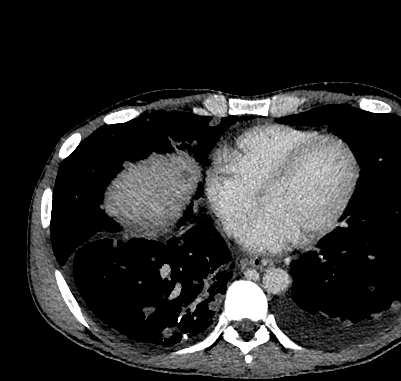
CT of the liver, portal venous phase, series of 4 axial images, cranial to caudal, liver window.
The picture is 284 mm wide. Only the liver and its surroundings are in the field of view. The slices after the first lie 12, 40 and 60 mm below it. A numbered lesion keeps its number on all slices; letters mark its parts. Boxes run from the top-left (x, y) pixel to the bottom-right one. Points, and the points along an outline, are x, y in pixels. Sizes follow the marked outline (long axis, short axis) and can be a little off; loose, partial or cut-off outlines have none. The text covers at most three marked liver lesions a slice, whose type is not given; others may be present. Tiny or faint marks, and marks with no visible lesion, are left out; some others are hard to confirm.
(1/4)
(1) This slice shows a hypoattenuating lesion in the liver. It is larger on the slices below. Location on the image: (185, 174).
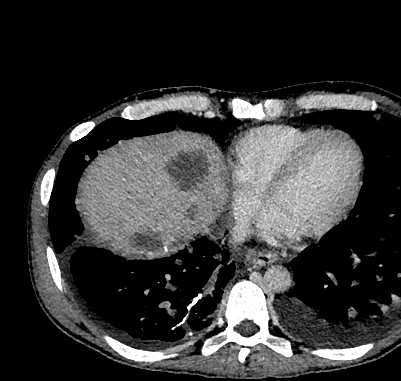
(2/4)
This slice shows three marked areas that join into one lesion outside it. (1a) Hypoattenuating, poorly enhancing part, in the liver, at (188, 170). It is larger on the slices below. (1b) Ovoid poorly enhancing, hypoattenuating part, in the right hepatic lobe, toward the back, at (148, 241). It is larger on the slices below. (1c) Round hypoattenuating part in the liver, at (193, 212). It is larger on the slices below. Part 1a is hypoattenuating to the liver parenchyma by about 45 HU (35 versus 80 HU).
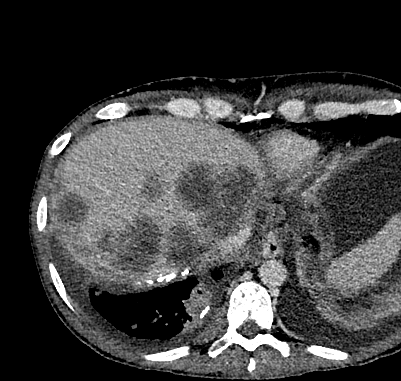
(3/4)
There are three marked areas on this slice; they are parts of two liver lesions. (1a) Large poorly enhancing, hypoattenuating part, in the liver, at (223, 199). (2) 2.5 x 2.4 cm poorly enhancing, hypoattenuating focal lesion in the right liver lobe, within (54, 193) to (88, 226). (1b) 1.8 x 1.4 cm hypoattenuating, poorly enhancing part in the right lobe, within (142, 174) to (162, 199). Part 1a's attenuation is about 40 HU; the adjacent liver is about 80 HU. Its outline is notched, as when neighboring lesions touch.
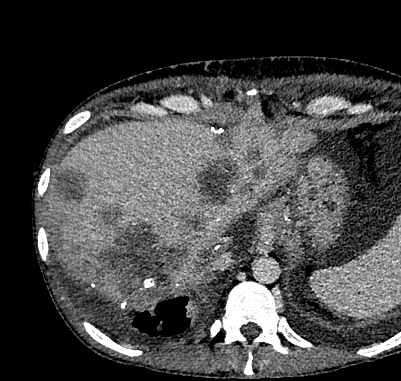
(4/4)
This slice shows six marked areas, which belong to three liver lesions. (1a) Hypoattenuating part mainly in the right lobe, 8.6 x 5.2 cm overall, outline 109,205 121,209 123,223 147,224 169,245 186,242 193,256 209,245 214,257 200,270 189,261 171,274 167,285 147,282 131,293 122,293 97,261 98,253 114,236 100,216. (1b) Hypoattenuating, poorly enhancing part, 4.2 x 3.9 cm, in the liver, within (196, 155) to (253, 208). (2) Rounded poorly enhancing, hypoattenuating focal lesion, 2.7 x 2.3 cm, in the right lobe, within (53, 169) to (86, 205). Part 1a is hypoattenuating to the liver parenchyma by about 35 HU (40 versus 75 HU). It could be a cluster of lesions or two adjacent lesions that have merged.
Summary: Marked liver lesions in both lobes, with areas that join one another between slices.